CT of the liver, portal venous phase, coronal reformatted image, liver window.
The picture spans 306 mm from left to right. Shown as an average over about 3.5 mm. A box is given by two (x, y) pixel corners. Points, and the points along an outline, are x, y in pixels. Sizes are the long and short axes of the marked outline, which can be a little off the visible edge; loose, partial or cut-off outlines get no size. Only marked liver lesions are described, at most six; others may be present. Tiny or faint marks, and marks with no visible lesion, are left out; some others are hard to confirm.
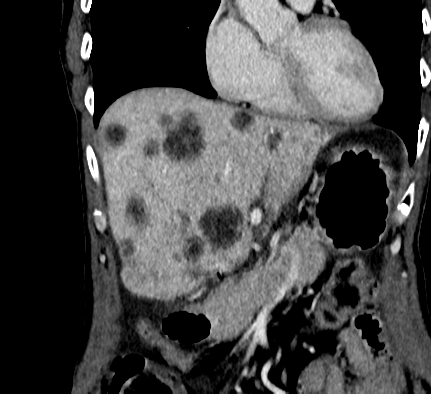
This plane shows seven marked areas, which belong to six liver lesions. (1a) Hypoattenuating part in the liver, at (220, 227). (2) Lobulated hypoattenuating mass lesion, 4.6 x 4.0 cm overall, in the liver, outline (183, 111) (192, 111) (195, 113) (201, 127) (204, 147) (200, 156) (191, 163) (179, 163) (178, 161) (173, 161) (162, 151) (159, 151) (153, 156) (147, 156) (145, 153) (145, 145) (147, 142) (150, 140) (157, 140) (161, 137) (161, 128) (158, 123) (161, 114) (182, 113). (1b) Oval hypoattenuating, poorly enhancing part, 2.4 x 1.7 cm, in the right liver lobe, outline (132, 196) (141, 197) (144, 200) (148, 212) (148, 222) (142, 227) (130, 225) (124, 215) (125, 203) (129, 197). (3) 1.8 x 1.7 cm hypoattenuating, poorly enhancing lesion in the right liver lobe, outline (111, 123) (121, 124) (126, 131) (123, 143) (117, 147) (109, 146) (104, 137) (104, 128). (4) 1.7 x 1.5 cm hypoattenuating, poorly enhancing focal lesion in the liver, outline (238, 110) (247, 110) (252, 114) (254, 120) (248, 129) (238, 130) (232, 126) (231, 118) (233, 114). (5) 1.4 x 1.0 cm ovoid hypoattenuating, poorly enhancing lesion in the liver, outline (274, 131) (278, 131) (281, 135) (281, 141) (276, 150) (270, 149) (268, 144) (269, 135). Part 1a is hypoattenuating to the liver parenchyma by about 45 HU (45 versus 90 HU). It enhances only in part, measuring from about 25 to 85 HU. It could be a cluster of lesions or two adjacent lesions that have merged.